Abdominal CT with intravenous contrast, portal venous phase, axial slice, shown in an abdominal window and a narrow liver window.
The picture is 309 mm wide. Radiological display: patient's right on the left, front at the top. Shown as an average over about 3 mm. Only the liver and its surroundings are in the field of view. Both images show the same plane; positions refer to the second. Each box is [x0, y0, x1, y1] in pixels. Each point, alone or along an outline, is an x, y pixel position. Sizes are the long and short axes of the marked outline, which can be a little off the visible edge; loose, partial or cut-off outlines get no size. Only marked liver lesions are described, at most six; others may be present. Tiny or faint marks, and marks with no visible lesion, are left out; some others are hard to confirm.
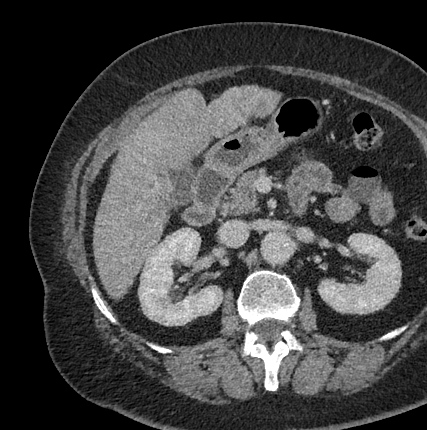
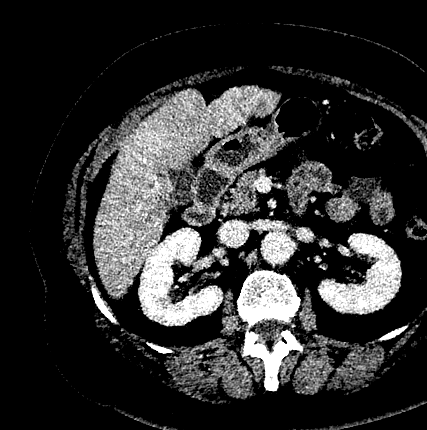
There is a hypoattenuating lesion in the right hepatic lobe. It is larger on the slices above. It measures about 50 HU against about 70 HU in the liver around it. Location on the image: (160, 207).